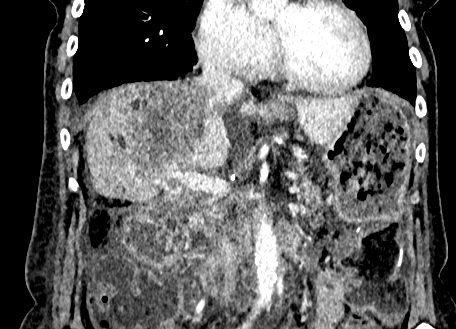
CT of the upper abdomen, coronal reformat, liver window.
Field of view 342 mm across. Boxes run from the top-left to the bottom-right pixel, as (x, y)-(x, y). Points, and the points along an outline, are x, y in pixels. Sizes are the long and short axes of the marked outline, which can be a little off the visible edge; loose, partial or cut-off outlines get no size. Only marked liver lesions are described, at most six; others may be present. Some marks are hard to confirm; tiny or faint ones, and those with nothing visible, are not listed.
Description: There is a large hypoattenuating lesion mainly in the right lobe. Its attenuation is about 45 HU; the adjacent liver is about 65 HU. Location on the image: (163, 124).
Conclusion: Large hypoattenuating lesion mainly in the right lobe.